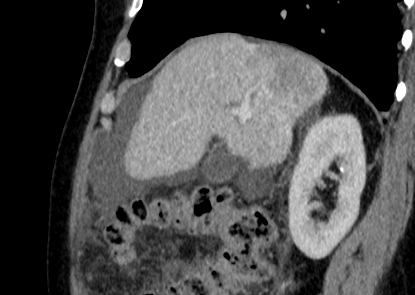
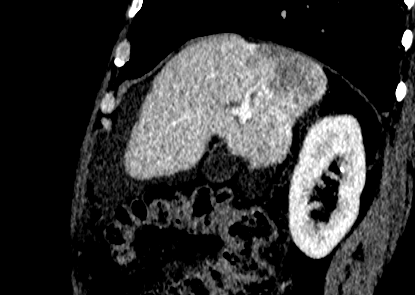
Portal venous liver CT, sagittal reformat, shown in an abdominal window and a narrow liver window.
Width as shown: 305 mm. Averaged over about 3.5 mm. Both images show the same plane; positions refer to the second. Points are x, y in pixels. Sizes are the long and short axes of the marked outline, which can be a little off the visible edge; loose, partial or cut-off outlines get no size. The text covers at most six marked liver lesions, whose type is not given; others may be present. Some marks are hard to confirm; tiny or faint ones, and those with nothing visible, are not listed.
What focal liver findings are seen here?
A large hypoattenuating lesion is seen in the right hepatic lobe.
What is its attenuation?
Its attenuation is about 85 HU; the adjacent liver is about 110 HU.
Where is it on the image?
It lies at (283, 69).